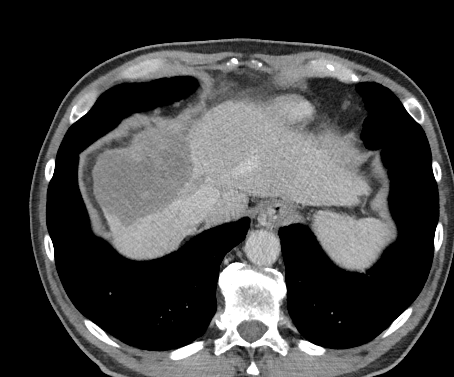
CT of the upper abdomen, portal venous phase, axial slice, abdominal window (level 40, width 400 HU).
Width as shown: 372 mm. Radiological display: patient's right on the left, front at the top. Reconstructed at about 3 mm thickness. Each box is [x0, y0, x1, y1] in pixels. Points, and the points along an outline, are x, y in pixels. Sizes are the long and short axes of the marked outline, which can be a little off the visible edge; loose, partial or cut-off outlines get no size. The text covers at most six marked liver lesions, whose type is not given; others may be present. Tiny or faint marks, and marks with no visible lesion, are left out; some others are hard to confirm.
- Findings: An ovoid hypoattenuating, poorly enhancing mass is seen mostly in the right hepatic lobe; it measures about 95 by 62 mm on this slice.
- Appearance: It measures about 55 HU against about 105 HU in the liver around it.
- Position: It lies within [94, 124, 191, 225].
- Impression: Ovoid hypoattenuating, poorly enhancing mass, 9.5 cm, mostly in the right hepatic lobe.